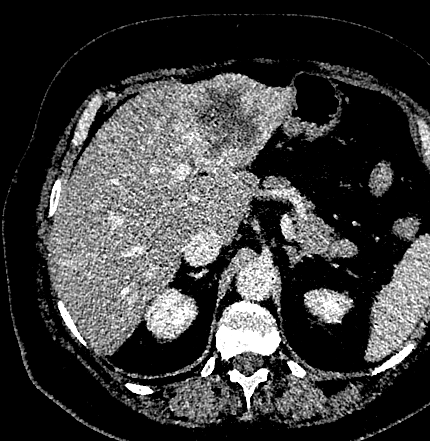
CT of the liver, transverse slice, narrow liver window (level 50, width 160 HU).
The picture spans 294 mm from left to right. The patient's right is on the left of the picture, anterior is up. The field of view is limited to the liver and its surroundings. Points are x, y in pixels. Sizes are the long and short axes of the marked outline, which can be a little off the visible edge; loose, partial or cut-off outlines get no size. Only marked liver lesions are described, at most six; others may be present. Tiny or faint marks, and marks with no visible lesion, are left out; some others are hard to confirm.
There is a hypoattenuating lesion in the left hepatic lobe, measuring about 56 x 49 mm. It is hypoattenuating to the liver parenchyma by about 35 HU (35 versus 70 HU).